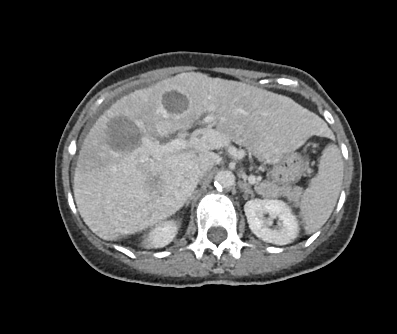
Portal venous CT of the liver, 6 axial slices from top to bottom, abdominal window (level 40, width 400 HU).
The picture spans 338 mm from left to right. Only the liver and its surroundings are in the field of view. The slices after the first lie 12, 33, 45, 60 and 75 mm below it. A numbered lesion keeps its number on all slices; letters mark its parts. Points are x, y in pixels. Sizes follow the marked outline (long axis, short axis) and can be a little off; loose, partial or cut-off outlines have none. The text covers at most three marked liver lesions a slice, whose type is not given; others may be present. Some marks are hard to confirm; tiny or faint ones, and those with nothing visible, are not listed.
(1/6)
Three marked liver lesions are seen on this slice. (1) 34 by 31 mm poorly enhancing, hypoattenuating mass in the right liver lobe, at (122, 134). (2) Hypoattenuating lesion, 24 by 19 mm, in the liver, at (174, 102). (3) Round hypoattenuating lesion, 17 by 15 mm, in the right liver lobe, at (154, 183). Lesion 1 is hypoattenuating to the liver parenchyma by about 60 HU (45 versus 105 HU). It is well circumscribed.
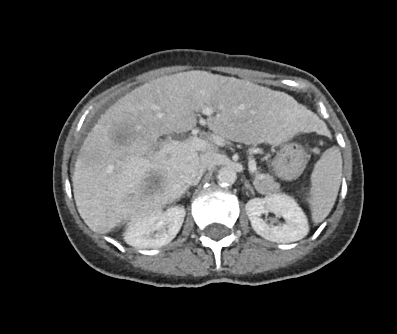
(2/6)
Two marked liver lesions are seen on this slice. (3) Hypoattenuating lesion, in the right lobe, at (154, 183). (1) Hypoattenuating, poorly enhancing lesion, 21 by 19 mm, in the right liver lobe, at (123, 134). Lesion 3's attenuation is about 65 HU; the adjacent liver is about 120 HU.
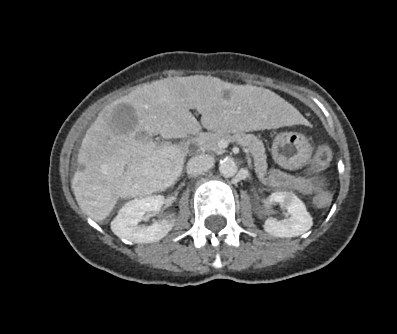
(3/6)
This slice shows four marked areas, which belong to three liver lesions. (4a) Rounded hypoattenuating, poorly enhancing part, 30 by 28 mm, in the right lobe, anteriorly, at (122, 118). (4b) Hypoattenuating part, 11 by 9 mm, in the right lobe, at (143, 135). (5) Hypoattenuating lesion, in the left liver lobe, at (226, 94). It is larger on the slices below. Part 4a's attenuation is about 50 HU; the adjacent liver is about 95 HU.
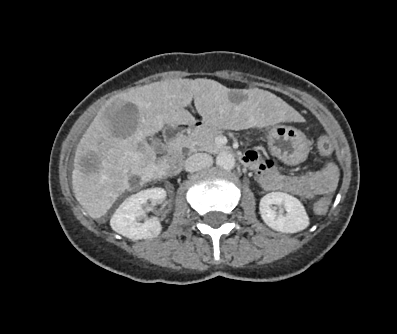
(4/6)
This slice shows five marked areas, which belong to four liver lesions. (4a) Round hypoattenuating, poorly enhancing part, 34 by 32 mm, in the right hepatic lobe, toward the front, at (121, 119). (6) Rounded hypoattenuating, poorly enhancing focal lesion, 20 by 19 mm, in the right lobe, at (89, 163). (5) 16 by 13 mm hypoattenuating focal lesion in the left lobe, subcapsular, at (236, 96). Part 4a measures about 45 HU against about 100 HU in the liver around it.
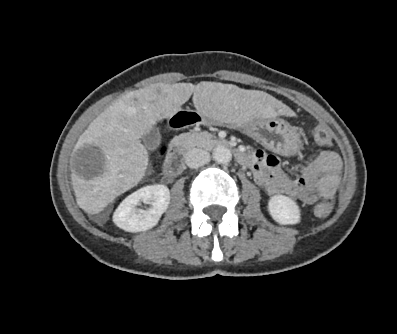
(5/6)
(6) Hypoattenuating lesion in the right lobe, about 31 by 30 mm. It measures about 30 HU against about 105 HU in the liver around it. It is well defined.
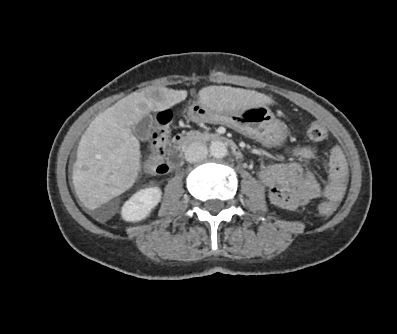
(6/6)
Three marked liver lesions are seen on this slice. (7) 15 by 11 mm ovoid hypoattenuating, poorly enhancing lesion in the liver, at (155, 96). (8) Hypoattenuating lesion, 6 mm, in the right hepatic lobe, anteriorly, at (143, 106). (6) Hypoattenuating focal lesion in the right liver lobe, at (85, 167). It is larger on the slices above. Lesion 8 is too small to characterize. Lesion 7's attenuation is about 60 HU; the adjacent liver is about 95 HU.
IMPRESSION: More than 15 liver lesions are marked in the scan in both lobes. The largest by volume spans 32 mm transverse, 35 mm anteroposterior and 45 mm craniocaudal, volume about 26 mL.